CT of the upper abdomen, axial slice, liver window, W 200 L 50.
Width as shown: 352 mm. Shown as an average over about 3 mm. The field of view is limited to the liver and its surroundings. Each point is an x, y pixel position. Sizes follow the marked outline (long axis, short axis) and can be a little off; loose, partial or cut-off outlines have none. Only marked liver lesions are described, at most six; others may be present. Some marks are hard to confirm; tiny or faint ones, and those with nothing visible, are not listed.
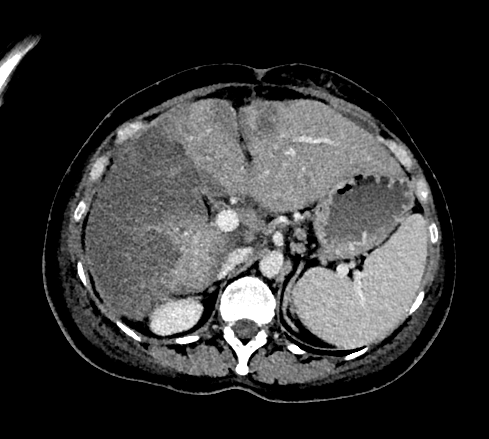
{"findings": "Two focal liver lesions are marked on this slice. (1) 13.6 x 7.3 cm hypoattenuating mass mostly in the right hepatic lobe, abutting the liver capsule, at (153, 177). (2) Hypoattenuating lesion, 2.3 x 1.9 cm, in the left liver lobe, at (268, 122).", "appearance": "Lesion 1's attenuation is about 25 HU; the adjacent liver is about 55 HU.", "impression": "Multiple liver lesions in both lobes, up to 13.6 cm here."}